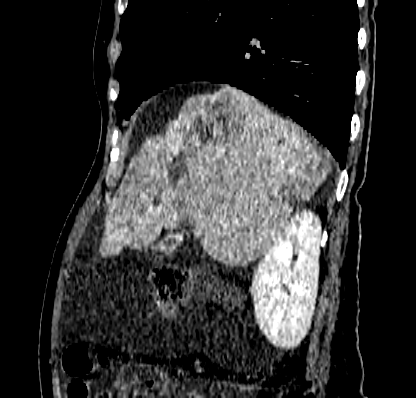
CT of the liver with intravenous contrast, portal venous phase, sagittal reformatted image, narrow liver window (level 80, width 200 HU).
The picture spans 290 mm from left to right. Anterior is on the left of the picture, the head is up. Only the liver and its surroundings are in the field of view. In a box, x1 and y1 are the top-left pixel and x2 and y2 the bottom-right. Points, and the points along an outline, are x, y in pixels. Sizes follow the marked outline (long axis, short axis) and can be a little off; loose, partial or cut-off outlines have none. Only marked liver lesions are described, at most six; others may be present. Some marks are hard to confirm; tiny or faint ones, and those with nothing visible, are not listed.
At least two marked liver lesions are seen on this plane. (1) Large lobulated faintly hypoattenuating mass, mostly in the right hepatic lobe, at (211, 122). (2) Hypoattenuating lesion in the right hepatic lobe, toward the back, at (288, 191). Lesion 1's attenuation is about 85 HU; the adjacent liver is about 100 HU. It enhances unevenly, from about 40 to 125 HU. It could be a cluster of lesions or two adjacent lesions that have merged.